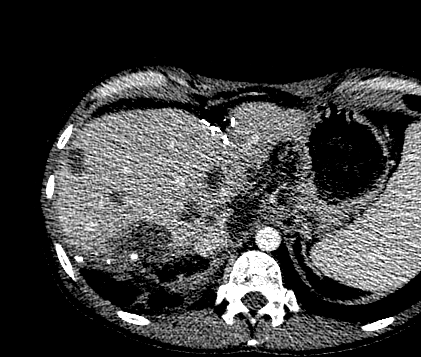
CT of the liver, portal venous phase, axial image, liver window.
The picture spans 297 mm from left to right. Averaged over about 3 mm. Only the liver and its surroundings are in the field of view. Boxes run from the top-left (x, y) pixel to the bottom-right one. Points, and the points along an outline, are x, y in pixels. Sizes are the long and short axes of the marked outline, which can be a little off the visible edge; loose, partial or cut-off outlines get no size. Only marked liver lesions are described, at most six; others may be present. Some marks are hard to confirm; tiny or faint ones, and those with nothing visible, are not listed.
FINDINGS: Five marked liver lesions are seen on this slice. (1) 44 x 28 mm ovoid hypoattenuating, poorly enhancing lesion in the liver, within (110, 222) to (171, 261). (2) 19 x 14 mm oval poorly enhancing, hypoattenuating lesion in the liver, within (66, 148) to (85, 174). (3) 18 x 15 mm rounded poorly enhancing, hypoattenuating focal lesion in the liver, within (205, 168) to (226, 191). (4) Rounded hypoattenuating, poorly enhancing lesion, 16 x 14 mm, in the liver, within (179, 201) to (200, 221). (5) Hypoattenuating lesion, 9 mm, in the liver, within (110, 192) to (121, 202). At this size, lesion 5 is too small to characterize. Lesion 1's attenuation is about 45 HU; the adjacent liver is about 85 HU.
Impression: Multiple liver lesions, up to 4.4 cm here. All are hypoattenuating to the liver.